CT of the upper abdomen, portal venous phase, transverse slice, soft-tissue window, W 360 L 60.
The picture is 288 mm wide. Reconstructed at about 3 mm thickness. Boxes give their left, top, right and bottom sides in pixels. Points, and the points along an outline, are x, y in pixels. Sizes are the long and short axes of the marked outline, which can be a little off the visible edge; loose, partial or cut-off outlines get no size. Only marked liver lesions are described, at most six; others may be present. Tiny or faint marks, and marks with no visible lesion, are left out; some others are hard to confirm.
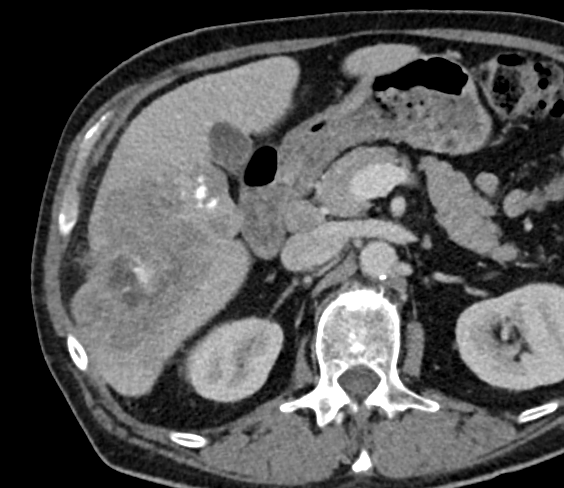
{"findings": "Hypoattenuating lesion in the right lobe, about 110 x 66 mm.", "appearance": "Its attenuation is about 70 HU; the adjacent liver is about 100 HU. It is heterogeneous, ranging from about 35 to 115 HU.", "position": "Its bounding box is left=74, top=165, right=230, bottom=354.", "impression": "Hypoattenuating lesion in the right lobe, 11.0 cm on this slice."}